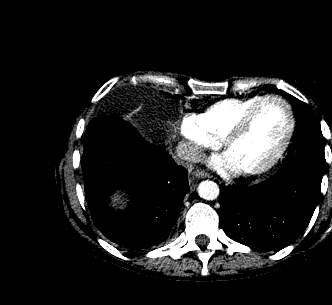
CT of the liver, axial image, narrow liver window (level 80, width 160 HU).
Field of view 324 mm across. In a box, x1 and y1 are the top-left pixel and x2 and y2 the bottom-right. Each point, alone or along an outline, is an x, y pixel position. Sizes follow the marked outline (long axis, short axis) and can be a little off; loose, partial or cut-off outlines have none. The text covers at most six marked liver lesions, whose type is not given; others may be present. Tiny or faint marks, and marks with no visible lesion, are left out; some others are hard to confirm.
FINDINGS: Focal lesion in the right lobe, toward the back, subcapsular. Location on the image: (114, 200).
IMPRESSION: Focal lesion in the right lobe on this slice.